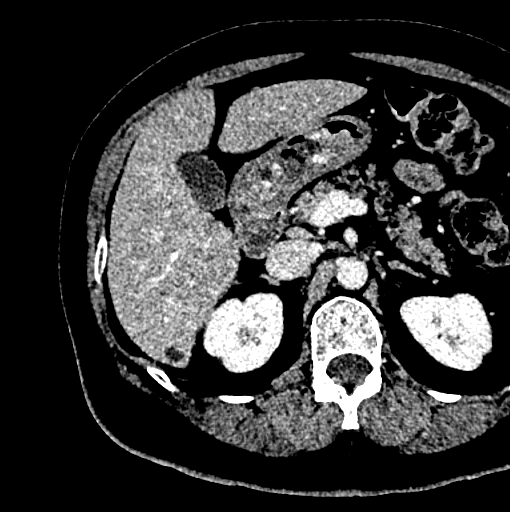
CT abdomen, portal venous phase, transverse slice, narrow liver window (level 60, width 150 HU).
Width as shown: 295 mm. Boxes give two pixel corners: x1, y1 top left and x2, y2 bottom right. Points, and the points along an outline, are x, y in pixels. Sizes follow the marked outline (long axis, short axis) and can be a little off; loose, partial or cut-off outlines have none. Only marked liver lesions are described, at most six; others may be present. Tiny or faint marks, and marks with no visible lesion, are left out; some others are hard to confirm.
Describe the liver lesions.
This slice shows two marked liver lesions. (1) Hypoattenuating lesion, 12 by 9 mm, in the right liver lobe, subcapsular, outline 171,347 176,348 183,354 184,357 181,361 173,363 166,358 165,351. (2) 3 mm hypoattenuating lesion in the right hepatic lobe, within x1=207 y1=255 x2=211 y2=259. Lesion 2 is too small to characterize.
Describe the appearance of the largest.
Lesion 1's attenuation is about 10 HU; the adjacent liver is about 80 HU.